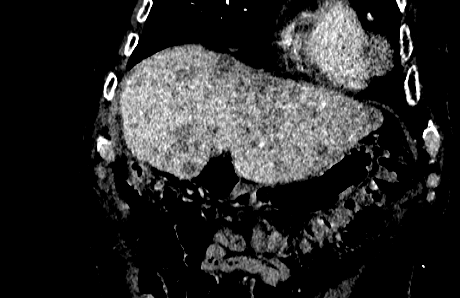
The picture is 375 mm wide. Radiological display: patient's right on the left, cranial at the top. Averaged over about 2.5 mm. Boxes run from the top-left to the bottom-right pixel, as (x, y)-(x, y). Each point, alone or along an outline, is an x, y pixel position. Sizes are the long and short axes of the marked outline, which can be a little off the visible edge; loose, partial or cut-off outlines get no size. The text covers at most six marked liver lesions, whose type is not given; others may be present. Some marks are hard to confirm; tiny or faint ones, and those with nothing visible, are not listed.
Abdominal CT with intravenous contrast, portal venous phase, coronal reconstruction, liver window.
Description: This plane shows eight marked areas, which belong to seven liver lesions. (1) Large lobulated faintly hypoattenuating mass in the left lobe, at (260, 96). (2a) Hypoattenuating part in the liver, at (186, 142). (3) Ovoid hypoattenuating focal lesion, 19 x 11 mm, in the liver, outline (188, 68) (196, 69) (199, 74) (198, 78) (193, 80) (181, 79) (177, 74) (177, 71) (180, 69). (2b) Hypoattenuating part, 13 x 11 mm, in the liver, outline (187, 161) (195, 163) (197, 167) (197, 170) (194, 173) (190, 173) (189, 175) (188, 173) (182, 171) (183, 163). (4) 12 x 10 mm round hypoattenuating lesion in the left hepatic lobe, abutting the liver capsule, outline (371, 112) (378, 112) (381, 115) (381, 121) (378, 123) (370, 123) (368, 121) (368, 115). (5) 10 x 9 mm hypoattenuating lesion in the left liver lobe, outline (320, 144) (326, 147) (326, 151) (324, 154) (321, 155) (317, 154) (316, 151) (317, 146). Lesion 1 is hypoattenuating to the liver parenchyma by about 15 HU (90 versus 105 HU). It could be a cluster of lesions or two adjacent lesions that have merged.
Summary: Multiple liver lesions. All are hypoattenuating to the liver.